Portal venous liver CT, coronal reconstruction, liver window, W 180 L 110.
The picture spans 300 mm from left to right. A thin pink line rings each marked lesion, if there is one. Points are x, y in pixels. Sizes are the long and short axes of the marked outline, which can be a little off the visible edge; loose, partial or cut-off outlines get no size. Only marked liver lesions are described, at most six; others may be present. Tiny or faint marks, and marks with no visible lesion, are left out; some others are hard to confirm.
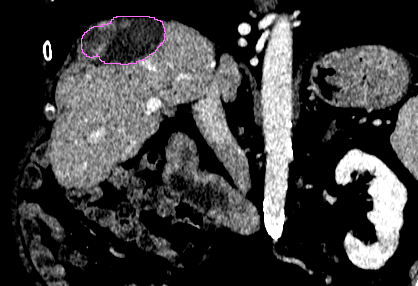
- Findings: Hypoattenuating mass lesion in the right hepatic lobe, subcapsular, about 6.0 x 3.4 cm.
- Appearance: It is hypoattenuating to the liver parenchyma by about 65 HU (50 versus 115 HU). It is partially enhancing, ranging from about 25 to 85 HU.
- Impression: Hypoattenuating mass lesion in the right hepatic lobe, up to 6.0 cm here.